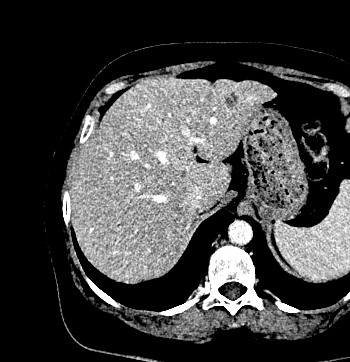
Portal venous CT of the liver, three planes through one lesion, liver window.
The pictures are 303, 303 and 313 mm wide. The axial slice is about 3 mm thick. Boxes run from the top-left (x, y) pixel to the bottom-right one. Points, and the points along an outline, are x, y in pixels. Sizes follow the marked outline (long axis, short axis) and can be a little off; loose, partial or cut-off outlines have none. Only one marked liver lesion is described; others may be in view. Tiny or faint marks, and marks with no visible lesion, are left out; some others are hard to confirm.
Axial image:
There is a rounded hypoattenuating, poorly enhancing lesion in the left lobe, measuring about 12 x 10 mm. Its attenuation is about 45 HU; the adjacent liver is about 85 HU. Outline: 231,93 233,93 236,96 237,101 233,106 228,106 225,100 226,97.
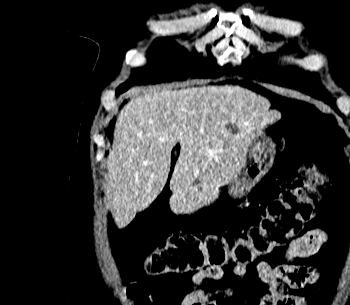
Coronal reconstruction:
12 x 9 mm. Its edge follows 228,123 235,124 237,126 238,131 236,133 232,133 228,131 225,126.
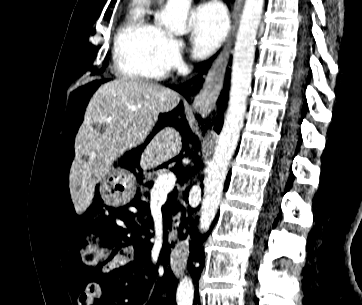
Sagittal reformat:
12 x 10 mm. Outline: 96,123 104,123 106,125 105,131 102,133 97,131 93,126.
IMPRESSION: The lesion has a longest axial diameter of 12 mm over all slices, spans 10 mm from top to bottom and holds about 0.64 mL.